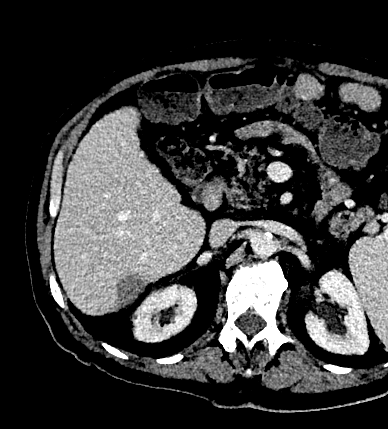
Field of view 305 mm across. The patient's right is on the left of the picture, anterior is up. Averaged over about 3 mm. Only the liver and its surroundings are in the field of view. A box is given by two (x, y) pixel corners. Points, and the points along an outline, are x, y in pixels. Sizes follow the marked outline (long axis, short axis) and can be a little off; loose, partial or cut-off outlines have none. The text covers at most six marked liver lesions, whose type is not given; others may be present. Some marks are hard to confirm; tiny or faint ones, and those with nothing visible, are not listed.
Portal venous liver CT, axial image, liver window, W 150 L 50.
{"findings": "There is a poorly enhancing, hypoattenuating lesion in the right hepatic lobe, posteriorly, subcapsular, measuring about 26 x 21 mm.", "appearance": "It measures about 40 HU against about 75 HU in the liver around it.", "position": "(117, 274)-(144, 304).", "impression": "Poorly enhancing, hypoattenuating lesion in the right hepatic lobe, up to 2.6 cm here."}